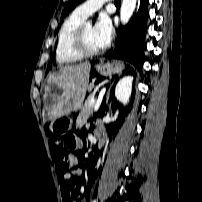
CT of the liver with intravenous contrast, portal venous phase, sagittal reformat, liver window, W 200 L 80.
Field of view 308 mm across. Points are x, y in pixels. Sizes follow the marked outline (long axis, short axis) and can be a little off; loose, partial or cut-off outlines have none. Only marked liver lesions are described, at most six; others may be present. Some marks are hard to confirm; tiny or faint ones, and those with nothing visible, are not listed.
FINDINGS: There are three marked areas on this plane; they are parts of two liver lesions. (1a) Poorly enhancing, hypoattenuating part, 45 by 27 mm, in the left lobe, at (54, 96). (1b) Mildly hypoattenuating part, in the left hepatic lobe, at (68, 105). (2) Hypoattenuating lesion, in the left lobe, at (57, 72). Part 1a is hypoattenuating to the liver parenchyma by about 40 HU (55 versus 95 HU).
Summary: Multiple liver lesions in the left lobe, up to 4.5 cm here. All are hypoattenuating to the liver.